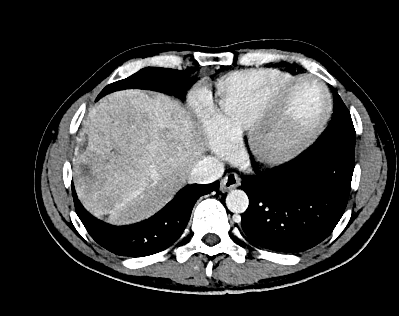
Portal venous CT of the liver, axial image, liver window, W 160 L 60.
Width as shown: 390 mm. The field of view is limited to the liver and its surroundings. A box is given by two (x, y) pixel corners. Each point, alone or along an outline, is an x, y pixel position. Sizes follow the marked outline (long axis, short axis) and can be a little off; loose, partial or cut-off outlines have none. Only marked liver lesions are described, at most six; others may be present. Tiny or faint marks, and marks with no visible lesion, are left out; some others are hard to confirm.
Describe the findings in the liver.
There is an ovoid nearly isoattenuating mass mostly in the right hepatic lobe, subcapsular, measuring about 12.3 x 7.6 cm.
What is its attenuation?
Its attenuation is about 85 HU; the adjacent liver is about 90 HU.
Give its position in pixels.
Position: (75, 91)-(154, 210).